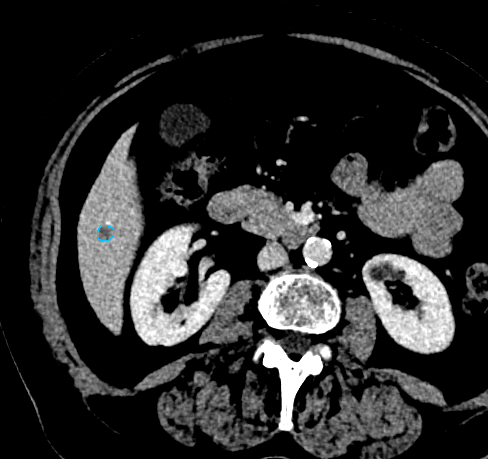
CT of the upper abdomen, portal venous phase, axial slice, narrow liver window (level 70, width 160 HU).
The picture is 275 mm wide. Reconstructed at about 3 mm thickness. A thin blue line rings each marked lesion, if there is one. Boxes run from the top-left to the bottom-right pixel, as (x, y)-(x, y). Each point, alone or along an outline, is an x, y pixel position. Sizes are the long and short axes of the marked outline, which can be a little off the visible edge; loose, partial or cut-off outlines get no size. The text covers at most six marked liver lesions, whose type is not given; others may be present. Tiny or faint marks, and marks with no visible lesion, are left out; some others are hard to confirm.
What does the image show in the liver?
There is a hypoattenuating lesion in the right hepatic lobe, measuring about 0.9 cm. It is too small to characterize.